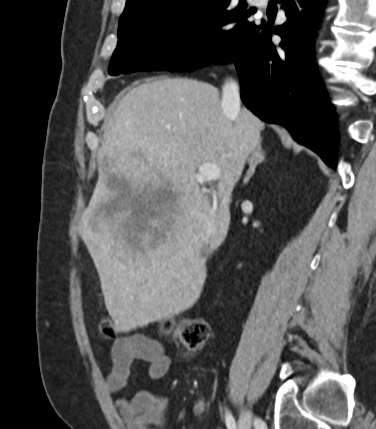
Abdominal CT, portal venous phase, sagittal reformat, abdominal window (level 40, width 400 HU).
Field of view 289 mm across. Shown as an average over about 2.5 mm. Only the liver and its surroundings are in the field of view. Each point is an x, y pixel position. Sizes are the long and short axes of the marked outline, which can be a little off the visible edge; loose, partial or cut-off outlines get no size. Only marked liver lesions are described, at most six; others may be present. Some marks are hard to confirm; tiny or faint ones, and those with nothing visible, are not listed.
Findings: There is a large hypoattenuating lesion mainly in the left lobe. Its attenuation is about 55 HU; the adjacent liver is about 100 HU. It is partially enhancing, ranging from about 20 to 90 HU. It lies at (142, 208).
Impression: Large hypoattenuating lesion mainly in the left lobe.